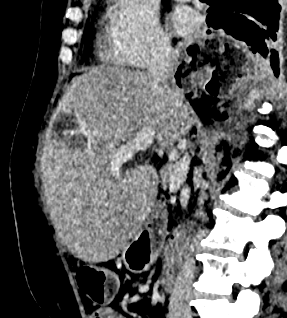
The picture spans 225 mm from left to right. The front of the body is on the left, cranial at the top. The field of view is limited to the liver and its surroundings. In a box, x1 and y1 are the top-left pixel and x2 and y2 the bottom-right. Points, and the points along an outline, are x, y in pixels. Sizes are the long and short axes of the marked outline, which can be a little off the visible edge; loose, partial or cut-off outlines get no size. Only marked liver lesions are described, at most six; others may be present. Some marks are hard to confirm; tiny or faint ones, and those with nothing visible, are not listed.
CT of the upper abdomen, portal venous phase, sagittal reformatted image, liver window, W 150 L 70.
There is an oval hypoattenuating lesion in the liver, measuring about 3.3 x 2.2 cm. It is hypoattenuating to the liver parenchyma by about 35 HU (50 versus 85 HU). It is partially enhancing, ranging from about 25 to 85 HU. Outline: 60,113 70,113 75,117 79,129 86,138 86,143 83,148 69,148 66,144 60,142 59,140 53,137 53,122.